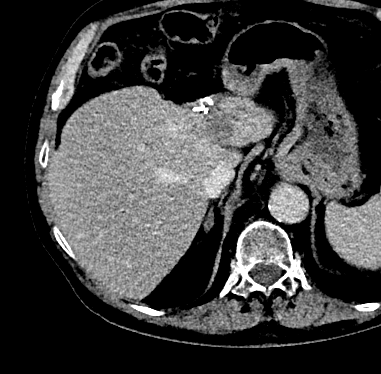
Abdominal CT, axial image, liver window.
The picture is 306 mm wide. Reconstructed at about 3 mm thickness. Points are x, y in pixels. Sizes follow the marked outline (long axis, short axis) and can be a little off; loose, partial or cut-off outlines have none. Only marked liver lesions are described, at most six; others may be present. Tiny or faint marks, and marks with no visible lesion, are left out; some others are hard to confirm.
Findings: Hypoattenuating mass in the liver. Its attenuation is about 50 HU; the adjacent liver is about 75 HU. Location on the image: (217, 126).
Impression: Hypoattenuating mass in the liver on this slice.